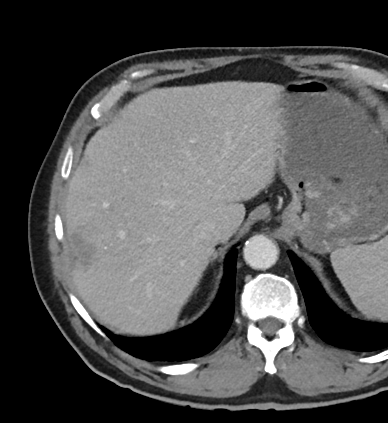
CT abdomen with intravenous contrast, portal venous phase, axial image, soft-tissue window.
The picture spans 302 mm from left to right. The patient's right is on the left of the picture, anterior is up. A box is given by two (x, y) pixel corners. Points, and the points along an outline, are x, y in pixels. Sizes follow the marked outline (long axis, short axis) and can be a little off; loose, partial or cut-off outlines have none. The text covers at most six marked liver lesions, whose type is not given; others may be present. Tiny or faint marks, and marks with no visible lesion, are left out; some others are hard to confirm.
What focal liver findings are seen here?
This slice shows a rounded hypoattenuating, poorly enhancing lesion in the right lobe. This slice passes near its upper end.
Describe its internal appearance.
Its attenuation is about 60 HU; the adjacent liver is about 90 HU.
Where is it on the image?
It lies at (80, 252).